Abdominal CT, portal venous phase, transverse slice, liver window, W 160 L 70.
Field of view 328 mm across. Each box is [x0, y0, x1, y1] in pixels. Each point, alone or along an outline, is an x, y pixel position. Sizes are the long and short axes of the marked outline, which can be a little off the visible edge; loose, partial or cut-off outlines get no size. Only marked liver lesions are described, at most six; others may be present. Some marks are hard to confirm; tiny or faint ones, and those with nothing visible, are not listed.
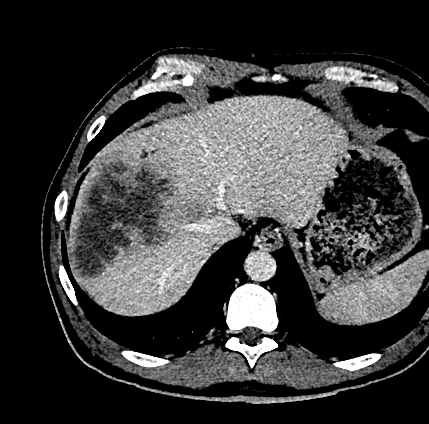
A large lobulated hypoattenuating lesion is seen mainly in the right lobe. Its attenuation is about 35 HU; the adjacent liver is about 90 HU. It enhances only in part, measuring from about 10 to 80 HU. It may consist of adjoining lesions. Location on the image: (126, 205).